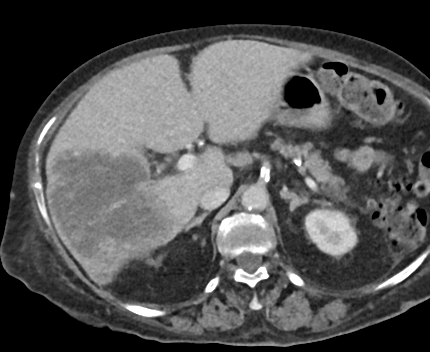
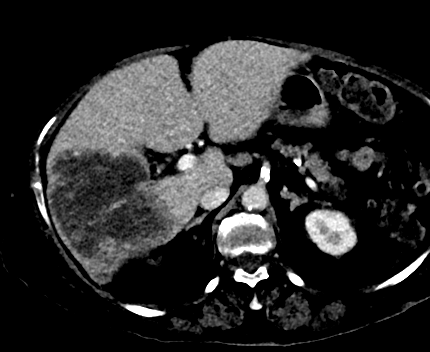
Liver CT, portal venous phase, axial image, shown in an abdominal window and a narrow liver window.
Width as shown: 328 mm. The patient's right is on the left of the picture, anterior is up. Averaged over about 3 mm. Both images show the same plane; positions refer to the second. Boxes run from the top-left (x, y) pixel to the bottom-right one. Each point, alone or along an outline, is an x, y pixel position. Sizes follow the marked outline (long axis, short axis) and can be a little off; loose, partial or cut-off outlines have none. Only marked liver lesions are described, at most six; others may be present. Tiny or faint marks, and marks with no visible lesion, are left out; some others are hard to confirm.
Findings: There is a hypoattenuating mass in the right lobe, measuring about 105 by 87 mm. It is hypoattenuating to the liver parenchyma by about 65 HU (45 versus 110 HU). It is partially enhancing, ranging from about 30 to 85 HU. Its outline runs through 66,150 137,157 147,171 145,187 166,208 173,222 165,238 137,248 123,248 121,255 115,251 111,257 115,270 107,281 97,277 103,264 79,255 51,212 51,166 55,157.
Summary: Hypoattenuating mass, 10.5 cm, in the right lobe.